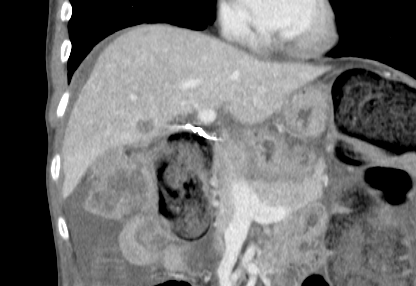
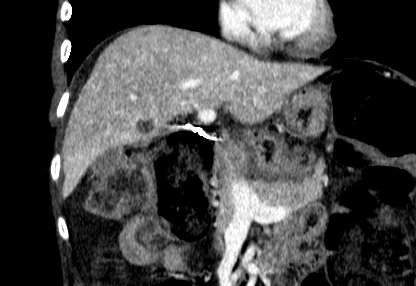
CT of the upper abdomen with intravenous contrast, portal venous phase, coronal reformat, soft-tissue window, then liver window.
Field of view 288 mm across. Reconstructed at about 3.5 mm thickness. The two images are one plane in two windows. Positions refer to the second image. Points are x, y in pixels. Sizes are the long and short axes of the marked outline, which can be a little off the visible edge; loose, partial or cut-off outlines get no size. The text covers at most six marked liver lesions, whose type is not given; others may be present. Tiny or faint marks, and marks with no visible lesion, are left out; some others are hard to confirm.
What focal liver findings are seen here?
This plane shows a rounded hypoattenuating lesion in the right liver lobe, about 13 x 12 mm.
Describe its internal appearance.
It measures about 65 HU against about 120 HU in the liver around it. Its margin is well defined.
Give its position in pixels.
It lies at (145, 127).